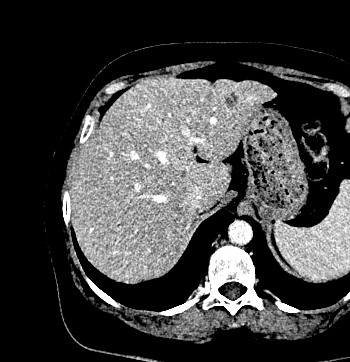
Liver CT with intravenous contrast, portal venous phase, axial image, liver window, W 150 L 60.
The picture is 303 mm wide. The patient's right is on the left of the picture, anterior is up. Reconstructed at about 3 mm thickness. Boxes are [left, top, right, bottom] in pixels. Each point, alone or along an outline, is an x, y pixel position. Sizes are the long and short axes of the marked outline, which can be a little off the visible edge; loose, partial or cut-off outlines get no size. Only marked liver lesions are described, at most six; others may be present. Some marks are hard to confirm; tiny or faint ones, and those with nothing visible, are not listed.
A rounded hypoattenuating, poorly enhancing lesion is seen in the left liver lobe; it measures about 12 x 10 mm on this slice. Its attenuation is about 45 HU; the adjacent liver is about 85 HU. Its edge follows 231,93 233,93 236,96 237,101 233,106 228,106 225,100 226,97.